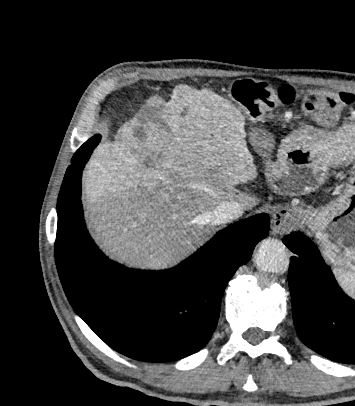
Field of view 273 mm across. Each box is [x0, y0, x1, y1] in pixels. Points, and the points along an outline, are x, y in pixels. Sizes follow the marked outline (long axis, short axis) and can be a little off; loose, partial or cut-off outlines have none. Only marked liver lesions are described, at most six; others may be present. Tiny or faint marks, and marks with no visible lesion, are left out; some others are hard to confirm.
Liver CT with intravenous contrast, portal venous phase, transverse slice, soft-tissue window.
{"findings": "Two focal liver lesions are marked on this slice. (1) Hypoattenuating mass lesion, in the liver, at (151, 133). (2) 0.5 x 0.3 cm hypoattenuating lesion in the liver, within [182, 110, 185, 115]. Lesion 2 is too small to characterize.", "appearance": "Lesion 1 is hypoattenuating to the liver parenchyma by about 25 HU (75 versus 100 HU). It enhances only in part, measuring from about 35 to 110 HU.", "impression": "Two liver lesions on this slice."}